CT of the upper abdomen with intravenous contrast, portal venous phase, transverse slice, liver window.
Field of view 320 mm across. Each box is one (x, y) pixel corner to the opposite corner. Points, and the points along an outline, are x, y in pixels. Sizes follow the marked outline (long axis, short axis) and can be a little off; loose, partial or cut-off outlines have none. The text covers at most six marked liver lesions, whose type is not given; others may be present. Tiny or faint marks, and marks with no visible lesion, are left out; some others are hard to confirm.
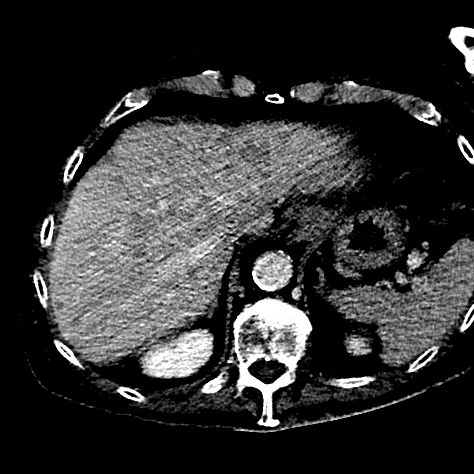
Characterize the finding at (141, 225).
Slightly hypoattenuating lesion in the right lobe. It is larger on the slices below. Its attenuation is about 105 HU; the adjacent liver is about 120 HU.
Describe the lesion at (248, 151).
Faintly hypoattenuating focal lesion in the left lobe. Its attenuation is about 95 HU; the adjacent liver is about 110 HU.